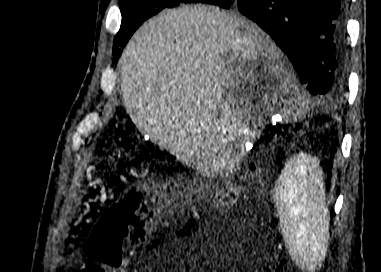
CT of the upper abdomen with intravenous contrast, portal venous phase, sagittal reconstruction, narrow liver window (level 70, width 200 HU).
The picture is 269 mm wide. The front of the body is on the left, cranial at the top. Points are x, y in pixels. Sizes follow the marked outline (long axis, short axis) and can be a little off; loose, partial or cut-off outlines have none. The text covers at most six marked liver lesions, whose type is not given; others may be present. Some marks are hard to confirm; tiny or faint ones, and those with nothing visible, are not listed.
FINDINGS: There is a large hypoattenuating lesion in the right liver lobe, posteriorly. It is hypoattenuating to the liver parenchyma by about 35 HU (45 versus 80 HU). A markedly hyperattenuating focus of over 1000 HU lies within it. It lies at (256, 86).
Summary: Large hypoattenuating lesion in the right liver lobe on this plane.